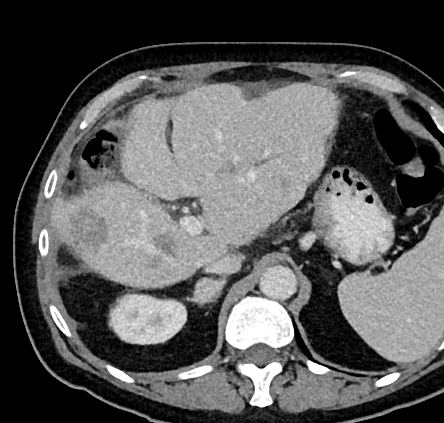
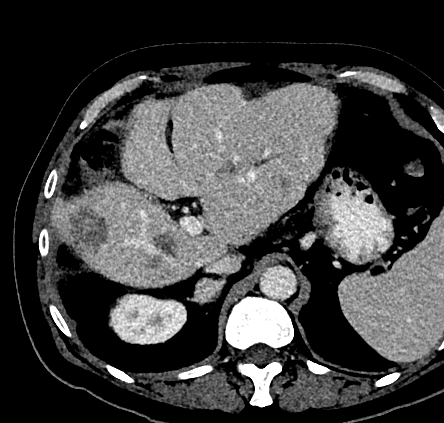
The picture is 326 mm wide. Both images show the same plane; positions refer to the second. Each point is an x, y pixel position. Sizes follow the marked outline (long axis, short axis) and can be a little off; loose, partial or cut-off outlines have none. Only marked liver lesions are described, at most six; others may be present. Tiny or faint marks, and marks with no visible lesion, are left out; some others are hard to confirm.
CT of the upper abdomen, portal venous phase, transverse slice, soft-tissue window, then liver window.
On this image: There are at least three marked areas on this slice; they are parts of at least two liver lesions. (1a) Rounded hypoattenuating part, 33 by 29 mm, in the right liver lobe, at (88, 230). (1b) Hypoattenuating part in the right lobe, 28 by 18 mm overall, at (166, 245). (2) Hypoattenuating focal lesion, 8 mm, in the left liver lobe, at (284, 183). Lesion 2 is too small to characterize. Part 1a measures about 70 HU against about 105 HU in the liver around it.
Impression: Multiple liver lesions in both lobes, up to 3.3 cm here. All are hypoattenuating to the liver.